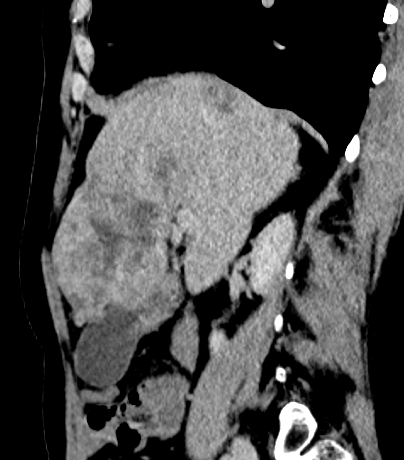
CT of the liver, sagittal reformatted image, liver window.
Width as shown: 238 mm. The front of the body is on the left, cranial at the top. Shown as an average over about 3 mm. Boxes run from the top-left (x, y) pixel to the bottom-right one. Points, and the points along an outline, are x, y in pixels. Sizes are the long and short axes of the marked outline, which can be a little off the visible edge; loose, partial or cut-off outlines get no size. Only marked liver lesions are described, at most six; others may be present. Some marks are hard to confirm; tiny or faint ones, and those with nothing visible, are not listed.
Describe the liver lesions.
This plane shows at least three marked liver lesions. (1) Large faintly hypoattenuating mass, in the liver, subcapsular, at (113, 230). (2) Mildly hypoattenuating lesion, in the liver, at (167, 176). (3) Oval hypoattenuating lesion, 23 x 15 mm, in the liver, abutting the liver capsule, within (203, 82) to (237, 113).
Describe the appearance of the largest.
Lesion 1 measures about 55 HU against about 65 HU in the liver around it.